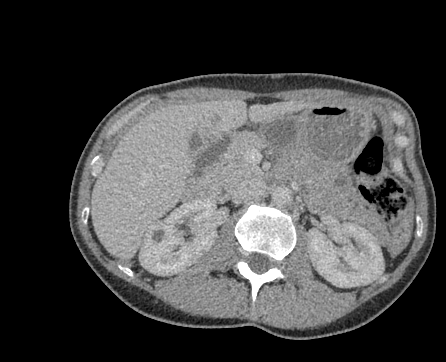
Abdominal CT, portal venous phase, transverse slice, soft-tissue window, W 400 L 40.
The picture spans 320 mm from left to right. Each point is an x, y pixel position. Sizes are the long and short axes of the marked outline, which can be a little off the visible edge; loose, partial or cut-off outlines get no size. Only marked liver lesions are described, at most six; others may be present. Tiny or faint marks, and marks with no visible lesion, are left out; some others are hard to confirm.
On this image: This slice shows a hypoattenuating lesion in the liver. It is larger on the slices above. It measures about 80 HU against about 100 HU in the liver around it. Location on the image: (213, 124).
Conclusion: Hypoattenuating lesion in the liver.